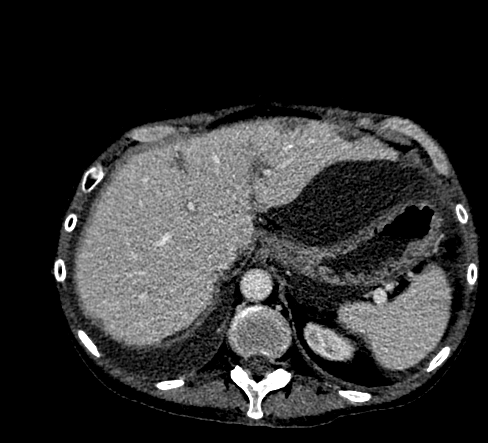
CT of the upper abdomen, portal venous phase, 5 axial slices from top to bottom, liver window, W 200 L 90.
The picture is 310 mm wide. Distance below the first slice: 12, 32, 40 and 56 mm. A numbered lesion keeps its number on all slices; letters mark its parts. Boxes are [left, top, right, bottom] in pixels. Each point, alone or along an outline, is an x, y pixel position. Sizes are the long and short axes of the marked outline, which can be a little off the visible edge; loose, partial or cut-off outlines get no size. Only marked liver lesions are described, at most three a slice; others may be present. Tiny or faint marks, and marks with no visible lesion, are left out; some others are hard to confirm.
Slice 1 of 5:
Two marked liver lesions are seen on this slice. (1) Poorly enhancing, hypoattenuating lesion, 1.3 x 0.7 cm, in the left lobe, within [281, 117, 300, 127]. (2) Hypoattenuating lesion, in the left hepatic lobe, at (347, 136). This slice passes near its upper end. Lesion 1 is hypoattenuating to the liver parenchyma by about 45 HU (60 versus 105 HU).
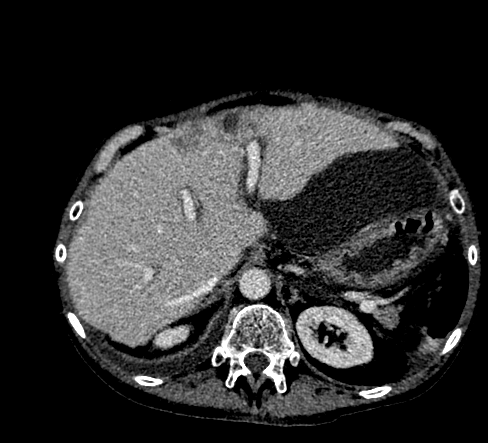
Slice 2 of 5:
This slice shows two marked areas that join into one lesion outside it. (3a) Hypoattenuating part, mainly in the left lobe, at (191, 136). It is larger on the slices below. (3b) Lobulated poorly enhancing, hypoattenuating part in the left hepatic lobe, at (231, 123). It is larger on the slices below. Part 3a's attenuation is about 80 HU; the adjacent liver is about 105 HU.
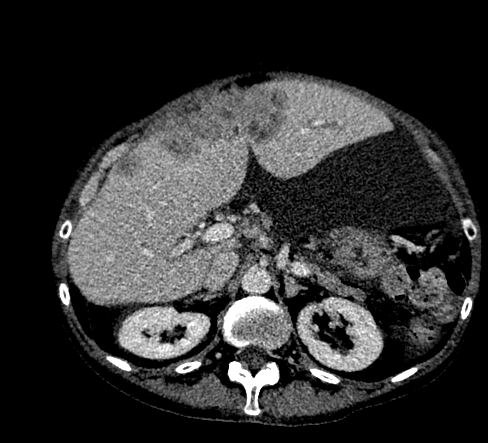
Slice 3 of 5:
Two focal liver lesions are marked on this slice. (3) Lobulated hypoattenuating lesion, 8.4 x 3.2 cm overall, mostly in the left hepatic lobe, within [162, 89, 285, 159]. (4) 1.6 x 1.4 cm hypoattenuating lesion in the liver, within [117, 155, 140, 177]. Lesion 3's attenuation is about 75 HU; the adjacent liver is about 105 HU. It could be a cluster of lesions or two adjacent lesions that have merged.
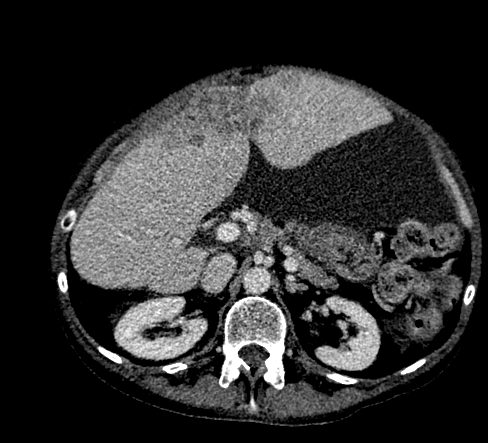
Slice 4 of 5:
This slice shows two marked liver lesions. (3) Large hypoattenuating mass mainly in the left lobe, at (216, 115). (5) Mildly hypoattenuating lesion, in the left lobe, at (289, 80). It is larger on the slices below. Lesion 3's attenuation is about 80 HU; the adjacent liver is about 100 HU.
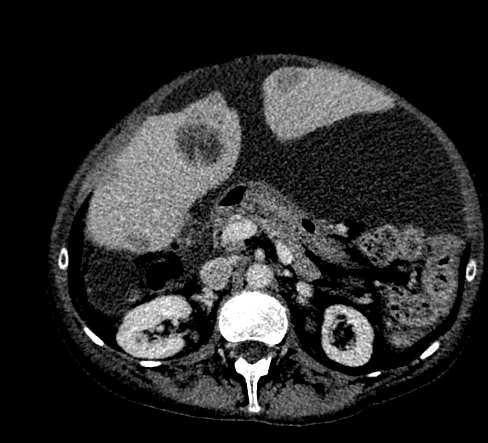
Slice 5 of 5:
Four focal liver lesions are marked on this slice. (3) Hypoattenuating, poorly enhancing lesion, mostly in the left hepatic lobe, at (198, 142). This slice passes near its lower end. (5) 1.9 x 1.6 cm hypoattenuating lesion in the left lobe, within [271, 69, 300, 93]. (6) Hypoattenuating focal lesion, 1.3 x 0.7 cm, in the right liver lobe, within [129, 237, 148, 249]. Lesion 3 is hypoattenuating to the liver parenchyma by about 55 HU (50 versus 105 HU).
Conclusion: These slices show seven marked liver lesions in both lobes.